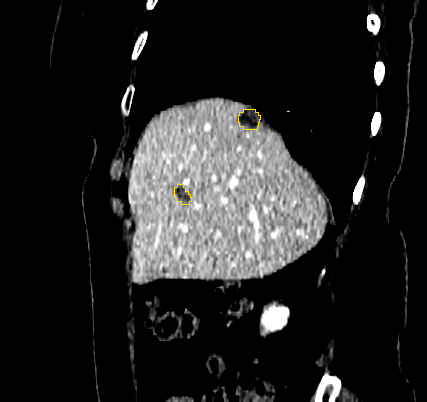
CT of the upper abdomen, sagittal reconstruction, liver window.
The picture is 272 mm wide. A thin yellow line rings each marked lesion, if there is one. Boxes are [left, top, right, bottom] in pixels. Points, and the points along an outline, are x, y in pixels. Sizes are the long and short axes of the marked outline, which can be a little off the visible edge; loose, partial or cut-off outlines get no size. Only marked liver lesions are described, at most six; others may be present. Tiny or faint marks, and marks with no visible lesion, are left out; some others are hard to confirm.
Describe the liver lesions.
Two focal liver lesions are marked on this plane. (1) Round hypoattenuating focal lesion, 14 by 13 mm, in the right liver lobe, subcapsular, at (249, 119). (2) 13 by 8 mm hypoattenuating lesion in the right hepatic lobe, at (180, 193).
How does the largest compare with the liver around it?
Lesion 1 measures about 55 HU against about 130 HU in the liver around it. Its margin is well defined.